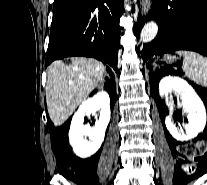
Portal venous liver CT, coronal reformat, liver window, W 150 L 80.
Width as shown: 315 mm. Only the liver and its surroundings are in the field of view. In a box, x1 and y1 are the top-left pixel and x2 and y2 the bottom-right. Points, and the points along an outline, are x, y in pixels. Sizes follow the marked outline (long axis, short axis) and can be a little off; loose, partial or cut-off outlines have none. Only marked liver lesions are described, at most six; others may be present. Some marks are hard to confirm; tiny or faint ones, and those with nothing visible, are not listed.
On this image: Two marked liver lesions are seen on this plane. (1) Hypoattenuating focal lesion in the right liver lobe, at (97, 82). This plane passes near its edge. (2) 13 x 11 mm hypoattenuating lesion in the right hepatic lobe, subcapsular, outline 65,58 70,59 70,61 71,62 69,63 68,65 66,65 66,64 63,62 63,59. Lesion 1 measures about 80 HU against about 110 HU in the liver around it.
IMPRESSION: Multiple liver lesions in the right lobe.